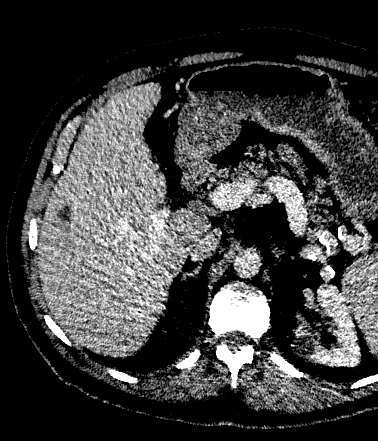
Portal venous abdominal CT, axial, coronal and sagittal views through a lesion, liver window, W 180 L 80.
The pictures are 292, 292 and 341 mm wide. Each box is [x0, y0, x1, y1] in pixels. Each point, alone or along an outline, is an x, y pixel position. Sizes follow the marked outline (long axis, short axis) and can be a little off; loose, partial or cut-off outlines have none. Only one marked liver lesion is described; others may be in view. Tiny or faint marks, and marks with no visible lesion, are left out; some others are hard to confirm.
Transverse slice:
There is a rounded hypoattenuating lesion in the right liver lobe, measuring about 12 x 10 mm. It measures about 25 HU against about 100 HU in the liver around it. It is well defined. Location on the image: [58, 207, 70, 221].
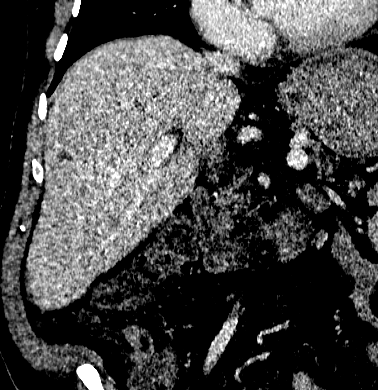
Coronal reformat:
11 x 10 mm. Position: [58, 150, 71, 161].
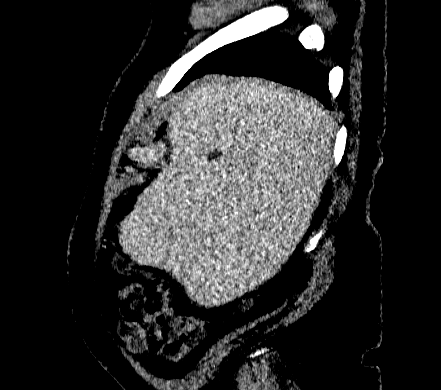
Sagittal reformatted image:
12 x 10 mm. Position: [207, 150, 221, 161].
IMPRESSION: The lesion has a longest axial diameter of 12 mm over all slices, spans 10 mm from top to bottom and holds about 0.62 mL.